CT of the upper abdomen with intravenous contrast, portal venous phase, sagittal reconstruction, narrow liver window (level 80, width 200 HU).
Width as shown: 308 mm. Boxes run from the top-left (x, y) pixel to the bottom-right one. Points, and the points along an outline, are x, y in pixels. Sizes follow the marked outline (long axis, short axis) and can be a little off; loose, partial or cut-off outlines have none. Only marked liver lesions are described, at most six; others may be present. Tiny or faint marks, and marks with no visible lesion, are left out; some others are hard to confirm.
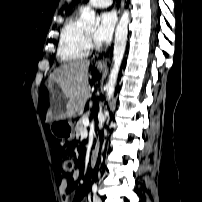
Findings: One marked liver lesion appears as two separate parts on this plane. (1a) Large lobulated hypoattenuating, poorly enhancing part in the left liver lobe, subcapsular, at (59, 101). (1b) Hypoattenuating part, in the left liver lobe, at (75, 111). Part 1a measures about 45 HU against about 90 HU in the liver around it. It could be a cluster of lesions or two adjacent lesions that have merged.